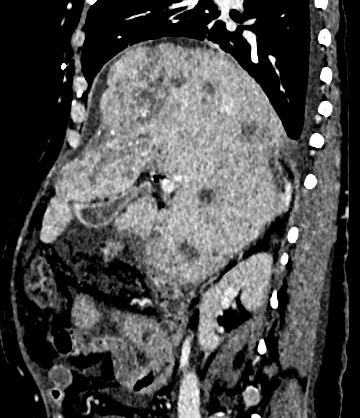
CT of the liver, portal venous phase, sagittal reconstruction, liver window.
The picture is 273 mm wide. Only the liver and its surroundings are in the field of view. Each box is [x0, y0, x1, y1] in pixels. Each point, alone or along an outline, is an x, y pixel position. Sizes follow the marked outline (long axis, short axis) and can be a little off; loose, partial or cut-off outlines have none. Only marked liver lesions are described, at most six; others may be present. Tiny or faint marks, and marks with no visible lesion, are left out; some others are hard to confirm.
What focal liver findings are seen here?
There are at least seven marked areas on this plane; they are parts of at least three liver lesions. (1a) Large faintly hypoattenuating part, in the liver, at (145, 97). (1b) Hypoattenuating part, in the liver, at (254, 133). (2) Hypoattenuating, poorly enhancing lesion, 1.6 x 1.3 cm, in the liver, within [179, 241, 197, 260]. (1c) Rounded hypoattenuating part, 1.4 x 1.3 cm, in the liver, within [198, 187, 214, 204]. (3) Hypoattenuating lesion in the liver, at (130, 231). This plane passes near its edge. (1d) 1.1 x 1.0 cm round poorly enhancing, hypoattenuating part in the liver, within [201, 82, 214, 94].
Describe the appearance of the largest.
Part 1a is hypoattenuating to the liver parenchyma by about 15 HU (80 versus 95 HU). It shows heterogeneous contrast enhancement, from about 50 to 105 HU. It could be a cluster of lesions or two adjacent lesions that have merged.